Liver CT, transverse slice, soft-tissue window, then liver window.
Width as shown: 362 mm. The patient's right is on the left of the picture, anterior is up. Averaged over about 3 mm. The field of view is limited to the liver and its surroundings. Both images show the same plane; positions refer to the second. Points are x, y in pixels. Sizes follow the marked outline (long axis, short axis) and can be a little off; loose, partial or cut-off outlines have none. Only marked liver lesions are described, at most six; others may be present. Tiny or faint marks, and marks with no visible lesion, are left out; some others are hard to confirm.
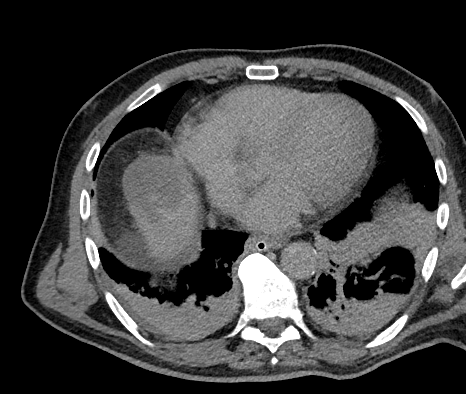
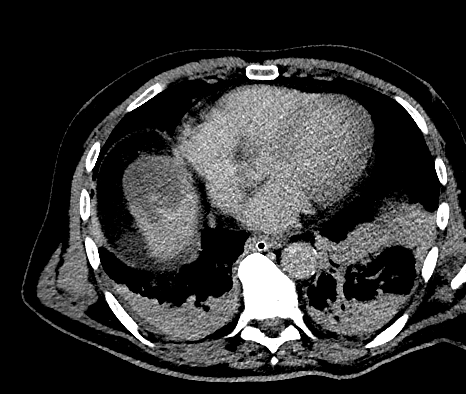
A hypoattenuating mass is seen mostly in the right hepatic lobe, abutting the liver capsule. It measures about 45 HU against about 70 HU in the liver around it. Location on the image: (151, 185).